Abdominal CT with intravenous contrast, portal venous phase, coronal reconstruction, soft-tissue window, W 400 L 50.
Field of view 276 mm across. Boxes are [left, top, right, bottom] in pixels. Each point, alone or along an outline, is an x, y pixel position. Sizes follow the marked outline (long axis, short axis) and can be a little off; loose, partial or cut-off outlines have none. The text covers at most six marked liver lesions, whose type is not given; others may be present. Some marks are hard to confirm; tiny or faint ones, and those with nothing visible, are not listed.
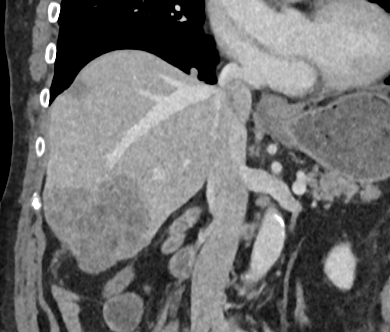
On this image: There is a hypoattenuating mass in the right hepatic lobe, subcapsular, measuring about 77 by 72 mm. It measures about 60 HU against about 105 HU in the liver around it. Position: [45, 174, 150, 269].
Impression: Hypoattenuating mass in the right hepatic lobe, 7.7 cm on this plane.